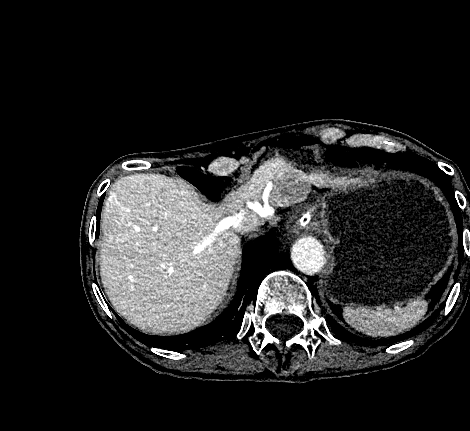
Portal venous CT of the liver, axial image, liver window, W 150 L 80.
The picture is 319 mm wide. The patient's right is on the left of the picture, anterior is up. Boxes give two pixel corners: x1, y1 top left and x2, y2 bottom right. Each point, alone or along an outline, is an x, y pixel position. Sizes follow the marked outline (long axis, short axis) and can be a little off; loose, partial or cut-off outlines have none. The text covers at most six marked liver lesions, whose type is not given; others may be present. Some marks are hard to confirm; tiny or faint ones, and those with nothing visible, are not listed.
Findings: This slice shows a hypoattenuating lesion in the liver, about 25 x 20 mm. Its attenuation is about 85 HU; the adjacent liver is about 110 HU. Location on the image: x1=271 y1=173 x2=305 y2=204.
Summary: Hypoattenuating lesion in the liver, up to 2.5 cm here.